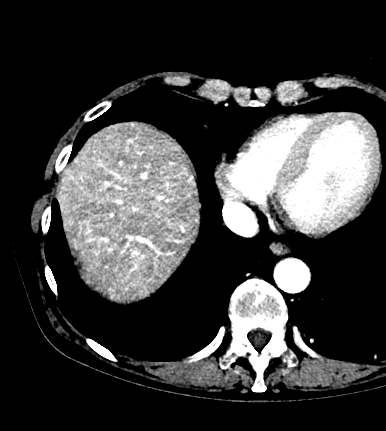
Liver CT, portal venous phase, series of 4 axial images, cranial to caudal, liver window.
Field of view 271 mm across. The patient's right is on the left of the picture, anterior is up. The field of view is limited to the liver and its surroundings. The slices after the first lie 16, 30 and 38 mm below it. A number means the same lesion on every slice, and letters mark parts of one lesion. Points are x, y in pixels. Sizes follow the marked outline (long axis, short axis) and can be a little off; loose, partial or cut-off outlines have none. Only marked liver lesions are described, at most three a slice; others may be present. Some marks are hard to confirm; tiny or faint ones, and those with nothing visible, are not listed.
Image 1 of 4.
No marked lesion here. Liver attenuation is about 105 HU.
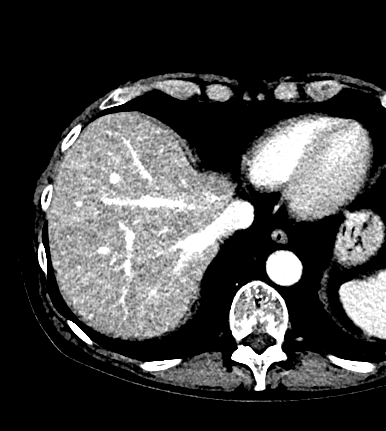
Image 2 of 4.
No marked lesion here. The liver measures about 105 HU.
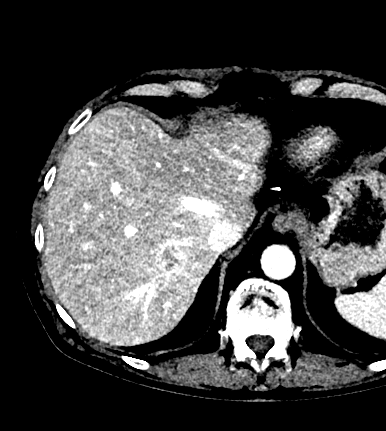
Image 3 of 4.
(1) Lesion in the right liver lobe. It lies at (169, 258).
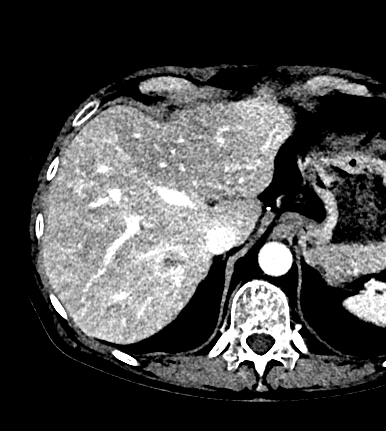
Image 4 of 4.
(1) Hypoattenuating lesion in the right lobe, about 13 by 10 mm. It is hypoattenuating to the liver parenchyma by about 40 HU (85 versus 125 HU). It lies at (171, 260).
Impression: The scan holds one marked liver lesion in the right lobe.